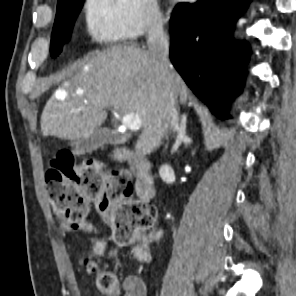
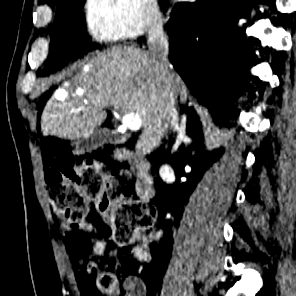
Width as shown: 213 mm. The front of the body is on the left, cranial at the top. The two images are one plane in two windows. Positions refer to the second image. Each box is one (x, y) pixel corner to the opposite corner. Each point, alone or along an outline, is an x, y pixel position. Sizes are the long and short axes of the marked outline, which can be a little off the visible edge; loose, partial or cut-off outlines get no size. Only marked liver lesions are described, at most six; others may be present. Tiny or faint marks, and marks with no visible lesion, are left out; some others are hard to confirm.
Abdominal CT, sagittal reconstruction, soft-tissue window, then liver window.
On this image: Four focal liver lesions are marked on this plane. (1) Markedly hyperattenuating lesion, 10 by 8 mm, in the left lobe, subcapsular, within (55, 90) to (67, 99). (2) Hyperattenuating lesion in the left hepatic lobe, at (66, 84). (3) Hyperattenuating focal lesion, in the left liver lobe, at (76, 91). (4) Hyperattenuating focal lesion, 5 by 3 mm, in the left lobe, within (84, 67) to (90, 70).
Summary: Multiple liver lesions in the left lobe. All are hyperattenuating to the liver.